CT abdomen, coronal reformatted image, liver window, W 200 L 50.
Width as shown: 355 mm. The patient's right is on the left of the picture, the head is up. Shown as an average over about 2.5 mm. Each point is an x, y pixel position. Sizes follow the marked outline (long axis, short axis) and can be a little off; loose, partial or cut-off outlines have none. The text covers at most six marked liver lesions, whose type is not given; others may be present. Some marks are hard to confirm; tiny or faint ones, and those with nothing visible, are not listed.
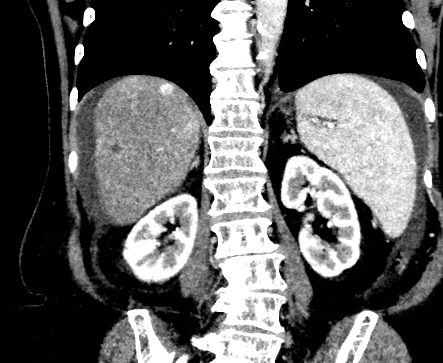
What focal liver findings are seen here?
Two focal liver lesions are marked on this plane. (1) 10 by 9 mm hyperattenuating lesion in the right lobe, subcapsular, at (166, 88). (2) Hypoattenuating lesion, 8 by 6 mm, in the right liver lobe, at (115, 148).
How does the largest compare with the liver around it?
Lesion 1 is hyperattenuating to the liver parenchyma by about 70 HU (135 versus 65 HU).